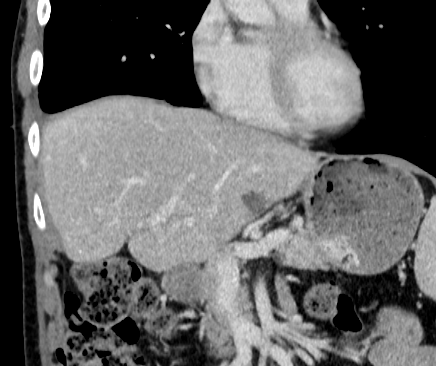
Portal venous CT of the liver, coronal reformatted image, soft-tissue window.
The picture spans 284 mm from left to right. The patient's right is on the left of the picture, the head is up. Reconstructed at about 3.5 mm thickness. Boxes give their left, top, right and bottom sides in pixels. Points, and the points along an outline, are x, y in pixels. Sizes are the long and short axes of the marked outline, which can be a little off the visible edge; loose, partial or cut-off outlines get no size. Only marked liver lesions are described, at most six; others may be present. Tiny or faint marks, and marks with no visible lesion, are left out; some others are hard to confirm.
FINDINGS: Round hypoattenuating lesion in the liver, about 17 by 15 mm. Its attenuation is about 40 HU; the adjacent liver is about 110 HU. Its margin is well defined. Position: left=243, top=192, right=266, bottom=214.
Impression: Round hypoattenuating lesion in the liver, 1.7 cm on this plane.